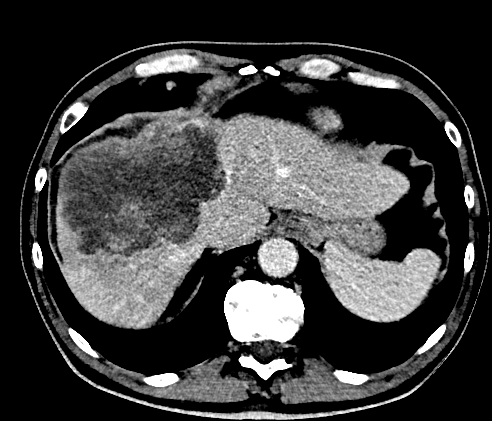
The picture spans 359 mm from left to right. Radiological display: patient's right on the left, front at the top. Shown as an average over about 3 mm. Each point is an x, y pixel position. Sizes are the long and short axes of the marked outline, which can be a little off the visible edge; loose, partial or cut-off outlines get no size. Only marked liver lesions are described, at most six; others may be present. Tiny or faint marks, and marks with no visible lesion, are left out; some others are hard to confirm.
CT of the upper abdomen, portal venous phase, axial slice, liver window, W 150 L 70.
Description: There is a poorly enhancing, hypoattenuating mass mainly in the right lobe, measuring about 132 by 98 mm. Its attenuation is about 40 HU; the adjacent liver is about 85 HU.
Conclusion: Poorly enhancing, hypoattenuating mass mainly in the right lobe, up to 13.2 cm here.